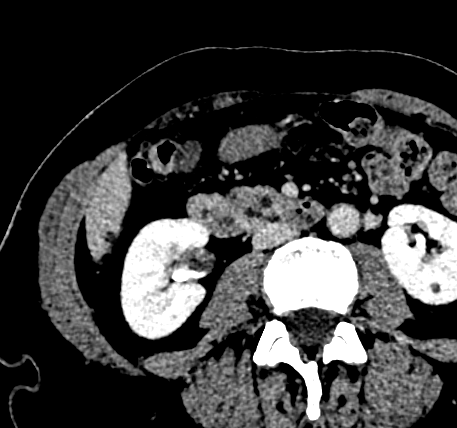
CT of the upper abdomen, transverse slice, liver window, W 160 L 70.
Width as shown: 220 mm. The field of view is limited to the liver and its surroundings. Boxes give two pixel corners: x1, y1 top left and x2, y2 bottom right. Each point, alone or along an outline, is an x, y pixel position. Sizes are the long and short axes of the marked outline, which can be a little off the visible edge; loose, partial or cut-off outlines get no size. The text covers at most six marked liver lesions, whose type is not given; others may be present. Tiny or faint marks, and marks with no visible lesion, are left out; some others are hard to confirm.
FINDINGS: This slice shows a hypoattenuating lesion in the right liver lobe, subcapsular, about 0.6 x 0.4 cm. At this size it is too small to characterize. Location on the image: x1=105 y1=232 x2=115 y2=243.
IMPRESSION: Hypoattenuating lesion in the right liver lobe, up to 6 mm here.